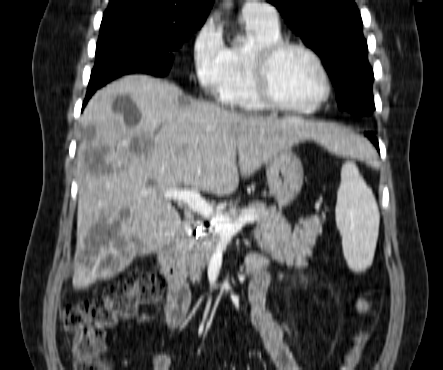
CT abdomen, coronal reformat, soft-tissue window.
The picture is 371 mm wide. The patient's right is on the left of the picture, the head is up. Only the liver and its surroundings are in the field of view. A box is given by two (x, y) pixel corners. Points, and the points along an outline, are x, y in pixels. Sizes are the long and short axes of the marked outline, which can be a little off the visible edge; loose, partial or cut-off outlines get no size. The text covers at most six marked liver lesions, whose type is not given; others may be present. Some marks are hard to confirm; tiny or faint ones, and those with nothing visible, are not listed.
{"findings": "Five marked liver lesions are seen on this plane. (1) Hypoattenuating mass, 64 by 49 mm, in the right liver lobe, abutting the liver capsule, within (78, 206)-(144, 276). (2) Large hypoattenuating mass lesion, in the right liver lobe, at (96, 160). (3) 32 by 20 mm oval hypoattenuating lesion in the right lobe, within (112, 95)-(140, 127). (4) Round hypoattenuating lesion, 11 by 10 mm, in the liver, subcapsular, within (178, 95)-(189, 106). (5) Hypoattenuating focal lesion, in the right lobe, at (151, 183).", "appearance": "Lesion 1 is hypoattenuating to the liver parenchyma by about 55 HU (50 versus 105 HU). It is heterogeneous, ranging from about 20 to 105 HU.", "impression": "Five liver lesions on this plane. All are hypoattenuating to the liver."}